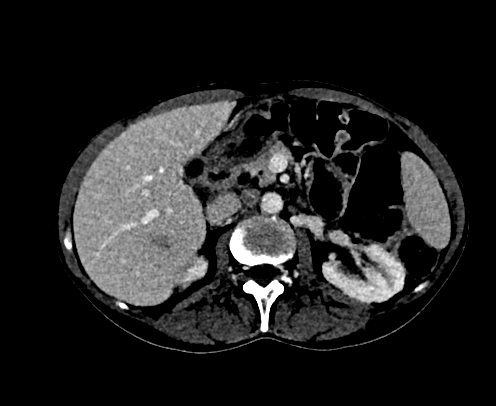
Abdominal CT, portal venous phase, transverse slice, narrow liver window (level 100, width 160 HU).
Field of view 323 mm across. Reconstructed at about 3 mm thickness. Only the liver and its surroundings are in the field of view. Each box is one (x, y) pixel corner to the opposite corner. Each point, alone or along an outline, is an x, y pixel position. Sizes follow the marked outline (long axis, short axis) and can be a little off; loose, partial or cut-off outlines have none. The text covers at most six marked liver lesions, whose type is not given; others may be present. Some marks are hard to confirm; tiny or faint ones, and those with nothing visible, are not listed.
This slice shows a hypoattenuating lesion in the right hepatic lobe. This slice passes near its upper end. It lies at (162, 241).